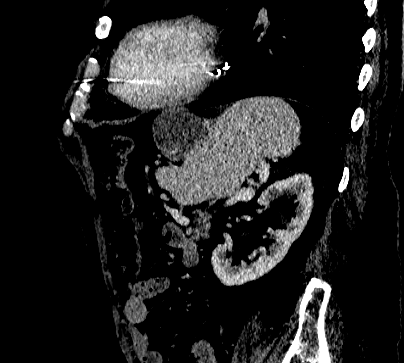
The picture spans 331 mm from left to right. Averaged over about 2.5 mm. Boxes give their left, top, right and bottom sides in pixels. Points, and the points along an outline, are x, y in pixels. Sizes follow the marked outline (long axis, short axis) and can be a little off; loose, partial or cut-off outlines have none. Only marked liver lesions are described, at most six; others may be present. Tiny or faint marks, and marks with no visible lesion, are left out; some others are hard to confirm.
CT abdomen, sagittal reformat, liver window, W 160 L 90.
There is a hypoattenuating lesion in the left liver lobe, measuring about 45 by 41 mm. It is hypoattenuating to the liver parenchyma by about 40 HU (45 versus 85 HU). Its edge follows (166, 111) (185, 111) (191, 113) (192, 116) (201, 118) (205, 123) (204, 127) (207, 133) (200, 139) (201, 143) (196, 146) (195, 153) (178, 157) (177, 160) (170, 160) (169, 157) (164, 156) (161, 148) (157, 148) (158, 144) (154, 143) (154, 123) (156, 118) (162, 116).